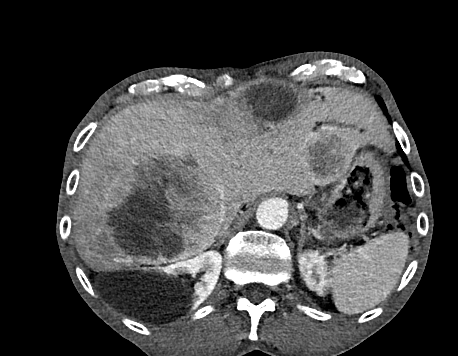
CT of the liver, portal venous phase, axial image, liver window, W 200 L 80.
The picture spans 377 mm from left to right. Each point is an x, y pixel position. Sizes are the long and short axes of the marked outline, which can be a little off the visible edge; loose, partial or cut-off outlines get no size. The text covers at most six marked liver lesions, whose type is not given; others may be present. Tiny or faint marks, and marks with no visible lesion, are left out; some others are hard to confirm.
On this image: Three focal liver lesions are marked on this slice. (1) Hypoattenuating mass lesion, 9.6 x 8.9 cm, mostly in the right hepatic lobe, at (162, 208). (2) Poorly enhancing, hypoattenuating mass lesion, in the left lobe, at (267, 101). It is larger on the slices below. (3) 3.8 x 3.3 cm rounded hypoattenuating mass in the left liver lobe, at (327, 156). Lesion 1 measures about 55 HU against about 90 HU in the liver around it. It is partially enhancing, ranging from about 20 to 95 HU.
Summary: Three liver lesions in both lobes, the largest 9.6 cm on this slice. All are hypoattenuating to the liver.